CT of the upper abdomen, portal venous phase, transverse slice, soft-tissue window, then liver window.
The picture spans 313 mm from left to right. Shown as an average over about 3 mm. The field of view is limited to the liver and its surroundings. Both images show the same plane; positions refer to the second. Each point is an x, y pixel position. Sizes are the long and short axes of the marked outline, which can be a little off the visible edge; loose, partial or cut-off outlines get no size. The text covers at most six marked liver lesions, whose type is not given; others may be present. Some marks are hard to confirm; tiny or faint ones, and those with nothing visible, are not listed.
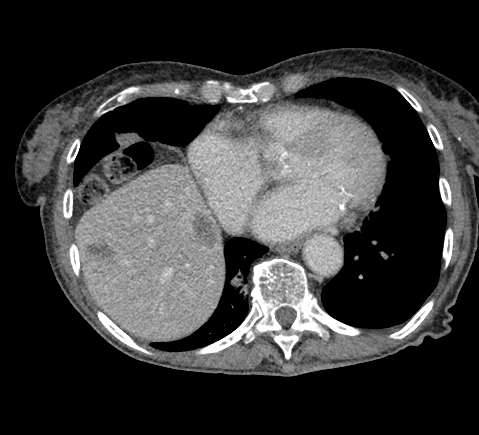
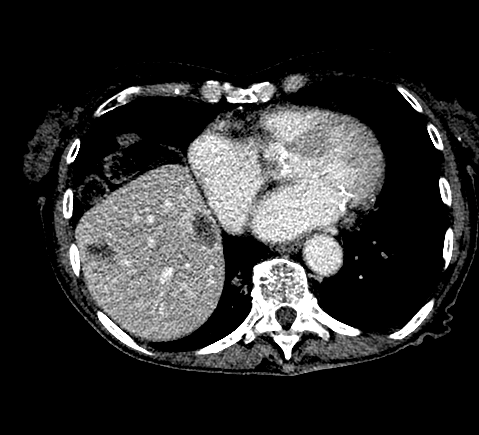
Two marked liver lesions are seen on this slice. (1) Oval hypoattenuating, poorly enhancing lesion, 22 x 14 mm, in the right hepatic lobe, at (205, 229). (2) 18 x 14 mm hypoattenuating, poorly enhancing lesion in the right hepatic lobe, at (102, 252). Lesion 1 is hypoattenuating to the liver parenchyma by about 50 HU (50 versus 100 HU).